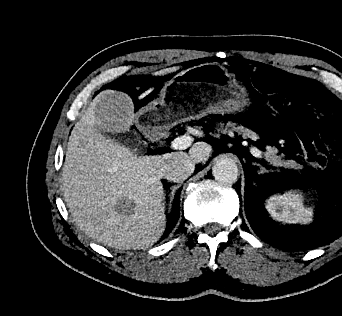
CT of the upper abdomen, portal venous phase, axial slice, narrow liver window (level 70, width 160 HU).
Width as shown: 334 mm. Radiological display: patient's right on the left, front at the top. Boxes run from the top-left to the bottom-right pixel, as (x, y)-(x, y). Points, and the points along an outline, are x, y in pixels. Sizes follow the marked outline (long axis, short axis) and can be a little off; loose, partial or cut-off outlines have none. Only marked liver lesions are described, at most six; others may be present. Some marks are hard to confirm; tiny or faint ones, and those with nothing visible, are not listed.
At least two marked liver lesions are seen on this slice. (1) 4.1 x 3.6 cm nearly isoattenuating lesion mainly in the right lobe, subcapsular, within (92, 94)-(131, 128). (2) Rounded hypoattenuating focal lesion, 2.2 x 2.1 cm, in the right hepatic lobe, within (114, 196)-(135, 216).